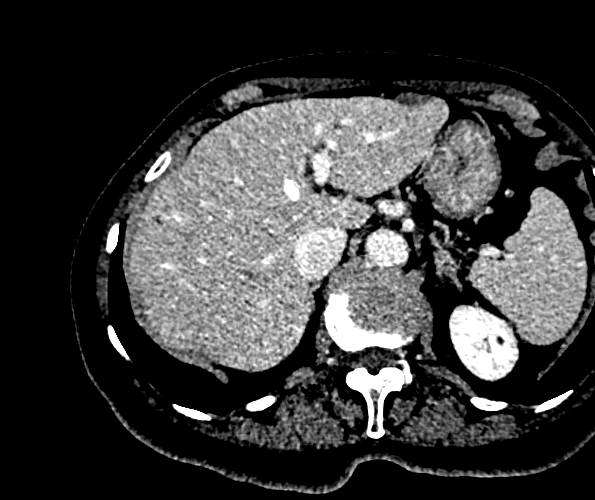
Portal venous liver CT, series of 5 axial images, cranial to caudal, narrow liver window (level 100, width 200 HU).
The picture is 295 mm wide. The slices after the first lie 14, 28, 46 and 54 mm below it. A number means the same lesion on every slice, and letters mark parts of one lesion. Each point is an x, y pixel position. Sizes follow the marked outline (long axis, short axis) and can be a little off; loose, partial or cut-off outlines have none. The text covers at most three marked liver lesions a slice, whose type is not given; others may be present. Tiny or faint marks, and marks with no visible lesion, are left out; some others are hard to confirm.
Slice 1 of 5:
(1) A hypoattenuating, poorly enhancing lesion is seen in the left lobe, abutting the liver capsule; it measures about 14 by 9 mm on this slice. It measures about 55 HU against about 130 HU in the liver around it. Position: (412, 101).
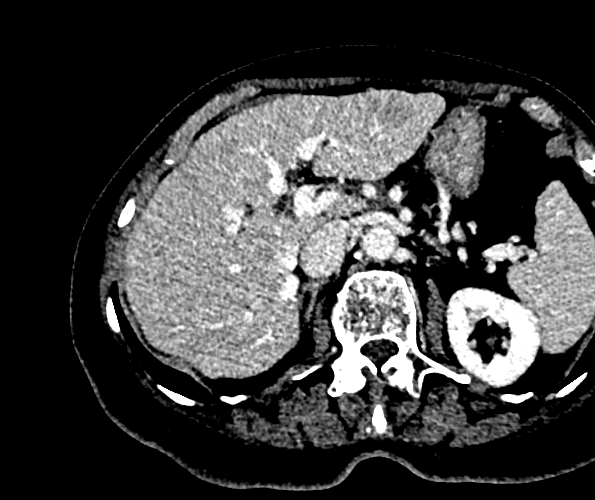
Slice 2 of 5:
(2) There is a rounded hypoattenuating lesion in the left hepatic lobe, measuring about 16 by 15 mm. It is hypoattenuating to the liver parenchyma by about 20 HU (110 versus 130 HU). Location on the image: (395, 110).
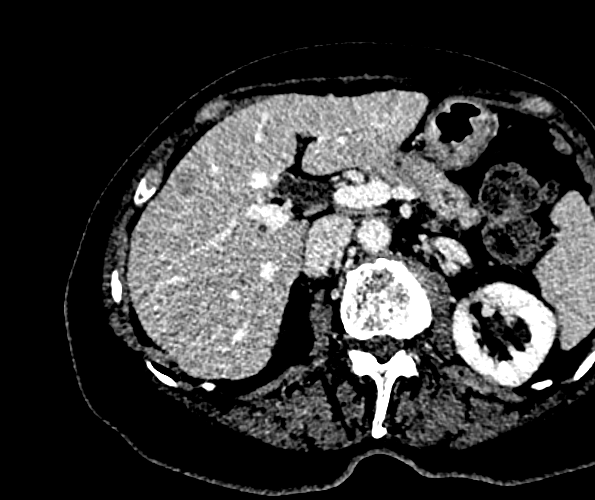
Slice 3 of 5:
(3) A round hypoattenuating focal lesion is seen in the right liver lobe; it measures about 13 by 11 mm on this slice. It measures about 100 HU against about 125 HU in the liver around it. It lies at (185, 180).
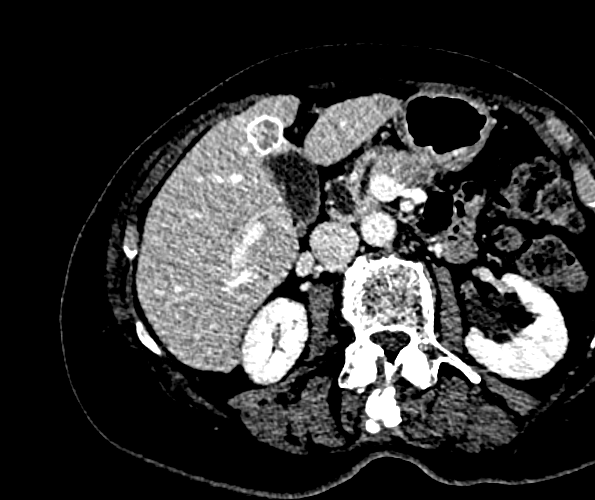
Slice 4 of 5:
(4) Nearly isoattenuating lesion in the liver. Its attenuation is about 125 HU; the adjacent liver is about 130 HU. It lies at (265, 134).
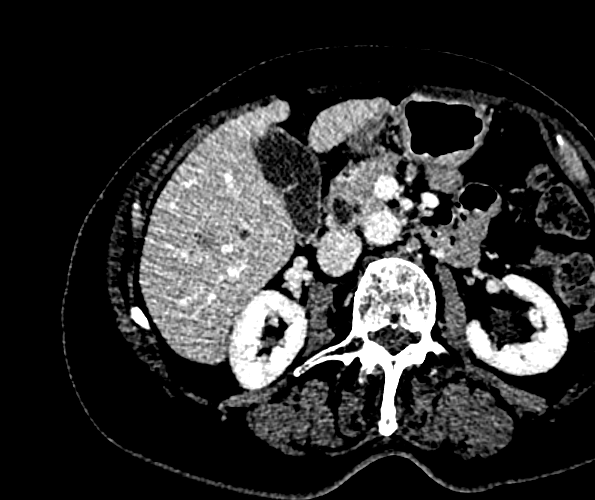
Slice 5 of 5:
This slice shows two marked liver lesions. (5) 11 by 9 mm round hypoattenuating lesion in the right liver lobe, at (206, 240). (6) Hypoattenuating focal lesion, 4 mm, in the right hepatic lobe, at (244, 233). At this size, lesion 6 is too small to characterize. Lesion 5's attenuation is about 90 HU; the adjacent liver is about 130 HU.
Conclusion: Six marked liver lesions are seen on these slices in both lobes. The largest is 1.8 x 1.5 x 1.7 cm in extent (transverse x anteroposterior x craniocaudal), about 2.1 mL.